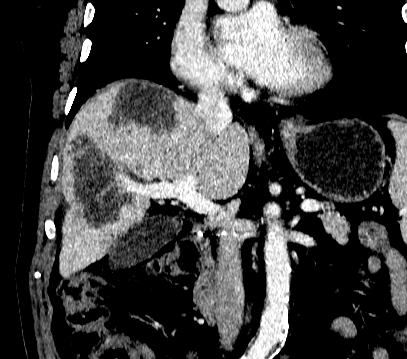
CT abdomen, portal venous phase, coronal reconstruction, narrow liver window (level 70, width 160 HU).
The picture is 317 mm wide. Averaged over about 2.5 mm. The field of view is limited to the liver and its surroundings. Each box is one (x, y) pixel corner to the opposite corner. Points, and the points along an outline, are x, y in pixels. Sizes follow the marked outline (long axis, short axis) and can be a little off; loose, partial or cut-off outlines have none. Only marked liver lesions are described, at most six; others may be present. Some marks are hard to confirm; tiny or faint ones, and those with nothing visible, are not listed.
This plane shows two marked areas that join into one lesion outside it. (1a) 73 x 43 mm hypoattenuating, poorly enhancing part in the right hepatic lobe, outline 80,135 87,137 96,148 112,160 117,167 118,179 124,190 131,196 131,203 125,204 119,210 116,220 99,226 89,225 85,219 79,215 79,205 75,199 74,178 71,170 74,156 72,152 72,141. (1b) 56 x 46 mm hypoattenuating part in the right liver lobe, subcapsular, outline 131,80 151,82 172,92 175,96 172,104 176,119 174,129 165,134 158,135 154,134 148,127 138,125 135,122 127,122 115,126 108,120 109,115 113,112 119,87 124,82. Part 1a is hypoattenuating to the liver parenchyma by about 60 HU (35 versus 95 HU).